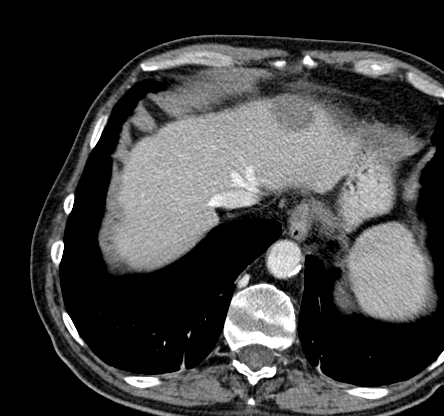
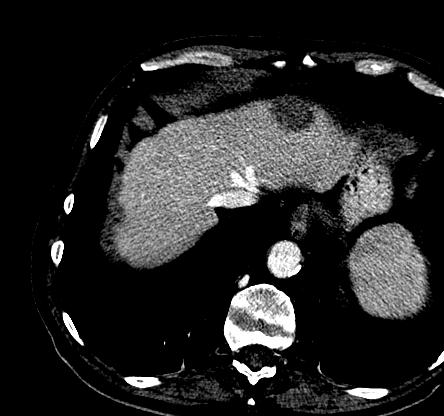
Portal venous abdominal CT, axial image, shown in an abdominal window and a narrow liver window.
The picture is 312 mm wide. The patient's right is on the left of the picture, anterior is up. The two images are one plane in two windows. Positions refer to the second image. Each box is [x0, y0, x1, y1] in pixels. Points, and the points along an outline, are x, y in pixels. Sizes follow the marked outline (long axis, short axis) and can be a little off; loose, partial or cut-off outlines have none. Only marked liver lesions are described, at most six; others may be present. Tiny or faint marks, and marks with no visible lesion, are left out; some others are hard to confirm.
A poorly enhancing, hypoattenuating lesion is seen in the left hepatic lobe; it measures about 3.2 x 2.6 cm on this slice. It is hypoattenuating to the liver parenchyma by about 50 HU (55 versus 105 HU). Its edge follows 282,96 290,96 300,99 310,107 313,114 313,121 307,129 298,132 284,132 279,130 273,124 269,109 273,101.